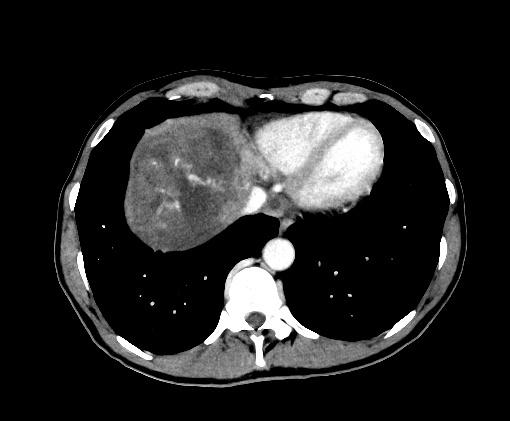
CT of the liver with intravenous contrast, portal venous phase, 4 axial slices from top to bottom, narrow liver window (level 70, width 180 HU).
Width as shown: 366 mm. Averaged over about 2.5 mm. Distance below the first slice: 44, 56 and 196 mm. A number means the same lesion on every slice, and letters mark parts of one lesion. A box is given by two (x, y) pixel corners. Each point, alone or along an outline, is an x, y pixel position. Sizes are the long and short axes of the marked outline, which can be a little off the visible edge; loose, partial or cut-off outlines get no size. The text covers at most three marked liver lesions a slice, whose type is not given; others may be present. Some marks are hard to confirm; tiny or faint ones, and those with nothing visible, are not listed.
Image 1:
(1) There is a large poorly enhancing, hypoattenuating lesion in the liver. It measures about 50 HU against about 95 HU in the liver around it. Location on the image: (171, 205).
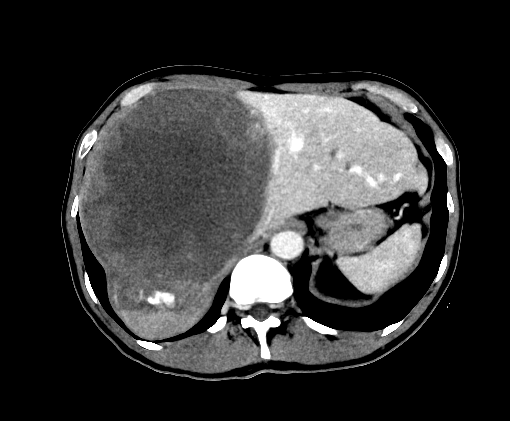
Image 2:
(1) There is an oval hypoattenuating, poorly enhancing mass lesion in the liver, measuring about 16.9 x 12.6 cm. It is hypoattenuating to the liver parenchyma by about 50 HU (35 versus 85 HU). Location on the image: (80, 85)-(272, 310).
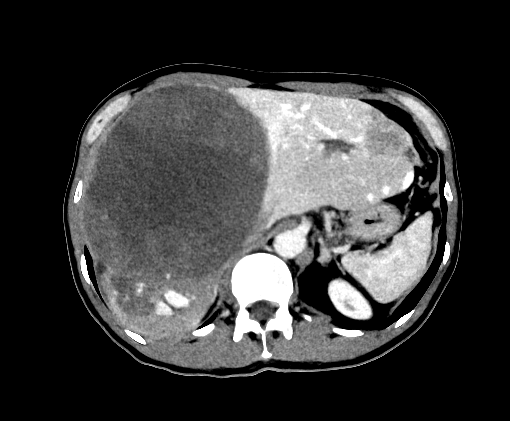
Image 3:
This slice shows three marked liver lesions. (1) Ovoid hypoattenuating, poorly enhancing mass lesion, 17.0 x 12.8 cm, in the liver, within (83, 85)-(268, 321). (2) Hypoattenuating mass lesion, 3.9 x 2.7 cm, in the left lobe, within (365, 118)-(412, 158). (3) Hypoattenuating, poorly enhancing lesion, in the left lobe, at (334, 145). Lesion 1 measures about 40 HU against about 85 HU in the liver around it.
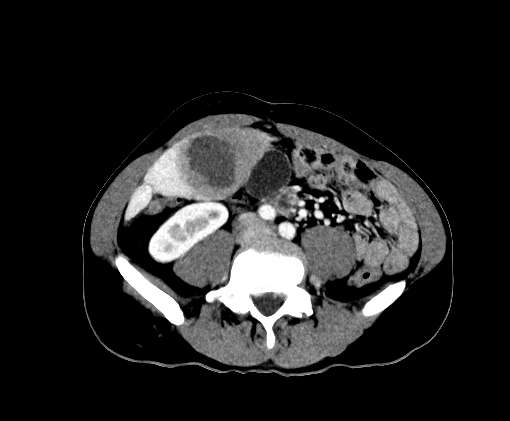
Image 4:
(4) There is a large hypoattenuating, poorly enhancing mass in the liver. It measures about 45 HU against about 85 HU in the liver around it. It lies at (212, 163).
IMPRESSION: These slices show four marked liver lesions in both lobes.